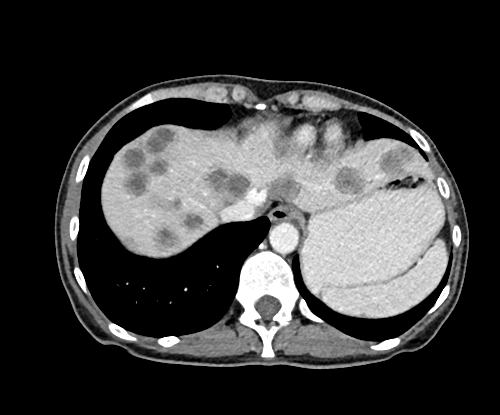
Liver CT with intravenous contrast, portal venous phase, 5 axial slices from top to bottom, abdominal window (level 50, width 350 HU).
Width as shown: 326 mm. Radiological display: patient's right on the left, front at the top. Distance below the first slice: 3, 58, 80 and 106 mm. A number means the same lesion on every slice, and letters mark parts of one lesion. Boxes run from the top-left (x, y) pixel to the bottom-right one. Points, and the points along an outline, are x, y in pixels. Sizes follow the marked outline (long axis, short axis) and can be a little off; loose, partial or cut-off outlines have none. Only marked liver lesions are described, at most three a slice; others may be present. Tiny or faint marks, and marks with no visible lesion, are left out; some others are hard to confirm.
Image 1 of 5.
This slice shows at least nine marked areas, which belong to at least eight liver lesions. (1) 50 x 30 mm hypoattenuating lesion mostly in the right hepatic lobe, abutting the liver capsule, within (121, 127) to (174, 195). (2) 29 x 21 mm hypoattenuating lesion in the liver, within (206, 168) to (249, 204). (3) 24 x 16 mm ovoid hypoattenuating lesion in the left lobe, subcapsular, within (379, 147) to (414, 176). Lesion 1 measures about 50 HU against about 130 HU in the liver around it. It enhances only in part, measuring from about 20 to 105 HU.
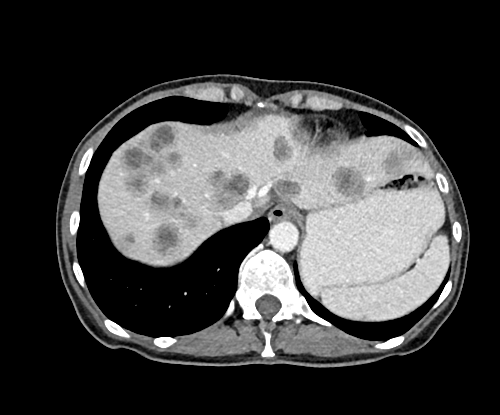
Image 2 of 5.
This slice shows nine marked liver lesions. (1) Lobulated hypoattenuating lesion mostly in the right hepatic lobe, abutting the liver capsule, 50 x 30 mm overall, within (121, 125) to (179, 192). (2) Hypoattenuating lesion, 27 x 22 mm, in the liver, within (209, 171) to (249, 207). (4) 24 x 20 mm rounded hypoattenuating lesion in the liver, within (333, 167) to (365, 198). Lesion 1 measures about 70 HU against about 135 HU in the liver around it. It is partially enhancing, ranging from about 25 to 110 HU.
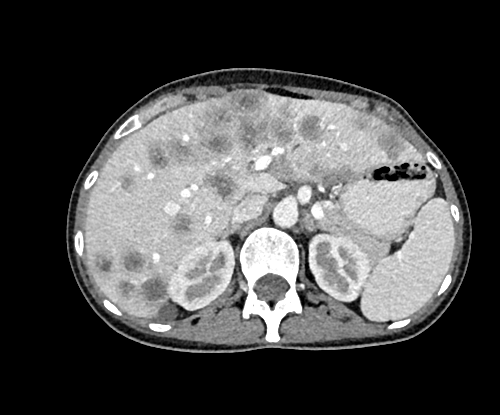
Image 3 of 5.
This slice shows seven marked areas, which belong to six liver lesions. (5a) Large hypoattenuating part, in the liver, at (249, 119). (6) Hypoattenuating lesion, 39 x 25 mm overall, in the right hepatic lobe, posteriorly, within (118, 250) to (167, 301). (7) Lobulated hypoattenuating lesion in the left lobe, 40 x 15 mm overall, outline 357,112 364,112 369,115 373,119 373,122 380,126 388,135 390,133 395,133 399,136 400,145 398,149 401,154 397,158 389,158 377,146 368,131 359,129 353,124 352,118. Part 5a measures about 95 HU against about 145 HU in the liver around it. It shows heterogeneous contrast enhancement, from about 50 to 140 HU.
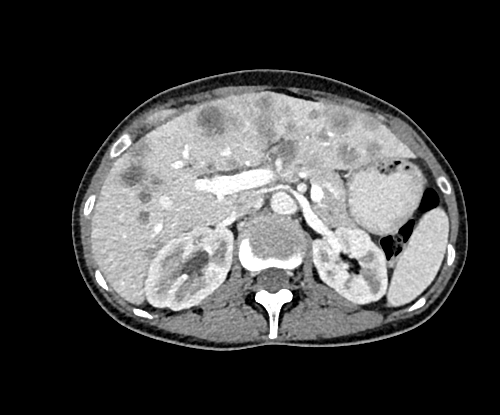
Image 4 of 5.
This slice shows seven marked areas, which belong to six liver lesions. (5) Large hypoattenuating lesion in the liver, at (272, 121). (8) Hypoattenuating mass lesion in the right liver lobe, at (134, 175). This slice passes near its upper end. (7a) Lobulated hypoattenuating part, 45 x 15 mm overall, in the left liver lobe, within (309, 110) to (376, 133). Lesion 5 measures about 100 HU against about 140 HU in the liver around it. It shows heterogeneous contrast enhancement, from about 50 to 145 HU.
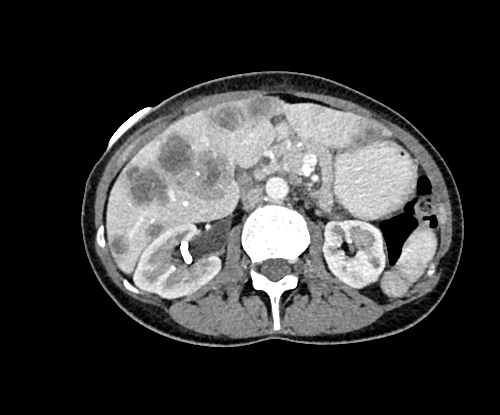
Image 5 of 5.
Five focal liver lesions are marked on this slice. (8) Lobulated hypoattenuating mass mostly in the right hepatic lobe, 70 x 39 mm overall, within (125, 134) to (231, 205). (5) Lobulated hypoattenuating mass lesion, in the liver, at (230, 118). This slice passes near its lower end. (7) Hypoattenuating focal lesion, in the left liver lobe, at (373, 132). This slice passes near its lower end. Lesion 8 measures about 70 HU against about 145 HU in the liver around it. It is partially enhancing, ranging from about 30 to 115 HU.
Conclusion: The scan holds more than 15 marked liver lesions in both lobes.